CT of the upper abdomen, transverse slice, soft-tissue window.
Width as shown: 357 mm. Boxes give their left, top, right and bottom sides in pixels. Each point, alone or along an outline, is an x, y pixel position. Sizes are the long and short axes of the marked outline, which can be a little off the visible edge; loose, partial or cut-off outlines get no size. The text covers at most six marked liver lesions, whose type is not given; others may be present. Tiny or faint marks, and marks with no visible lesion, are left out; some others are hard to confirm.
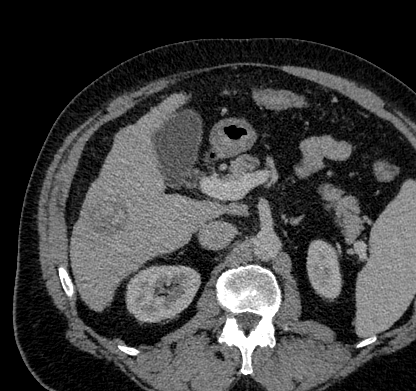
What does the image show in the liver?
Hypoattenuating lesion in the right liver lobe, about 38 by 30 mm.
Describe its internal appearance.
It measures about 50 HU against about 70 HU in the liver around it.
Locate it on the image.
It lies within left=84, top=200, right=127, bottom=234.